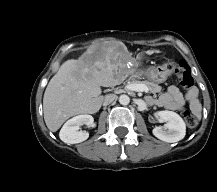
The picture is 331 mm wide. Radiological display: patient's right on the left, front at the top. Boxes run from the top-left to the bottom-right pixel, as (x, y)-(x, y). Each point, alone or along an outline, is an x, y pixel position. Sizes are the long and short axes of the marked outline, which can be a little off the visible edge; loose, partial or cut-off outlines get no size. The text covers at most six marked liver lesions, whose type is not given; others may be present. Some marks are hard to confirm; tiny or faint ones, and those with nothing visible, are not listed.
CT abdomen, portal venous phase, axial image, soft-tissue window.
Description: This slice shows three marked areas that join into one lesion outside it. (1a) Large hypoattenuating part, mostly in the left hepatic lobe, at (114, 53). (1b) Ovoid hypoattenuating part, 18 by 13 mm, in the right lobe, outline (77, 68) (79, 69) (80, 73) (81, 74) (81, 78) (80, 79) (76, 79) (73, 75) (73, 71). (1c) Hypoattenuating part, in the liver, at (88, 75). Part 1a is hypoattenuating to the liver parenchyma by about 20 HU (75 versus 95 HU). Its outline is notched, as when neighboring lesions touch.